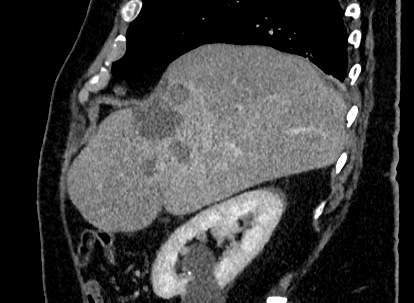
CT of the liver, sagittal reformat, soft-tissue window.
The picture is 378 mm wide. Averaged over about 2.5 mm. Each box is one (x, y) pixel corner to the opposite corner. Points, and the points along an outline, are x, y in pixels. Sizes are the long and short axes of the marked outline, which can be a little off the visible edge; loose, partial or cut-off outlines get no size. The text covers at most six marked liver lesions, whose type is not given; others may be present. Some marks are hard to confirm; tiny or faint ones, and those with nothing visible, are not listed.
Description: One marked liver lesion appears as three separate parts on this plane. (1a) 61 by 43 mm hypoattenuating part in the right liver lobe, outline 177,83 182,84 187,89 188,97 186,100 176,107 176,110 182,117 182,122 175,129 174,134 172,136 161,139 150,139 141,136 137,130 134,128 132,123 134,106 153,98 154,96 165,91 173,84. (1b) 24 by 15 mm hypoattenuating part in the right hepatic lobe, outline 174,139 182,141 188,147 189,156 187,161 185,162 179,161 174,155 174,153 170,147 170,145. (1c) Hypoattenuating part, 14 by 11 mm, in the right liver lobe, outline 148,161 151,162 154,166 154,172 151,176 148,176 144,172 142,167 143,164. Part 1a measures about 25 HU against about 75 HU in the liver around it.